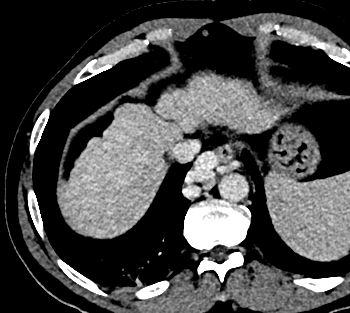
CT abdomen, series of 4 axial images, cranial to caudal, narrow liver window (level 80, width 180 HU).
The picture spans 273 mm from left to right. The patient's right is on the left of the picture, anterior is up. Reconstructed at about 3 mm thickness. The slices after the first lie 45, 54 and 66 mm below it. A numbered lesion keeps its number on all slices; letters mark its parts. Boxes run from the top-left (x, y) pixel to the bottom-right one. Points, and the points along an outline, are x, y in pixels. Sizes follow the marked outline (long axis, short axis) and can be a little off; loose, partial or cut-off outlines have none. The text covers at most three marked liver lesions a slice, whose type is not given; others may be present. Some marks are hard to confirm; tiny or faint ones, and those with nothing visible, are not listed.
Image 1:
No liver lesion is outlined on this slice. Liver attenuation is about 105 HU.
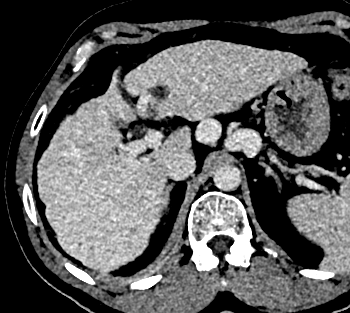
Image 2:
(1) Round hypoattenuating focal lesion in the liver, about 15 x 12 mm. Its attenuation is about 30 HU; the adjacent liver is about 110 HU. Its bounding box is (150, 85) to (167, 100).
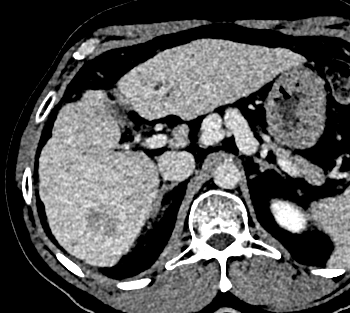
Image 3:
(2) This slice shows an oval hypoattenuating lesion in the right lobe, toward the back, about 27 x 18 mm. It measures about 90 HU against about 120 HU in the liver around it. Position: (87, 208) to (118, 235).
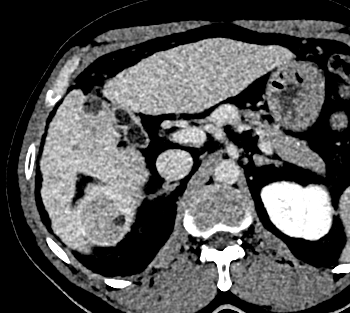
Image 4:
Two focal liver lesions are marked on this slice. (2) Hypoattenuating lesion, 37 x 29 mm, in the right hepatic lobe, posteriorly, within (84, 196) to (125, 241). (3) Round hypoattenuating lesion, 16 x 15 mm, in the right liver lobe, anteriorly, within (83, 96) to (102, 114). Lesion 2's attenuation is about 95 HU; the adjacent liver is about 115 HU. It is heterogeneous, ranging from about 40 to 115 HU.
Summary: Three liver lesions are marked in the scan. The largest has a longest axial diameter of 37 mm over all slices, spans 32 mm from top to bottom and holds about 17 mL.